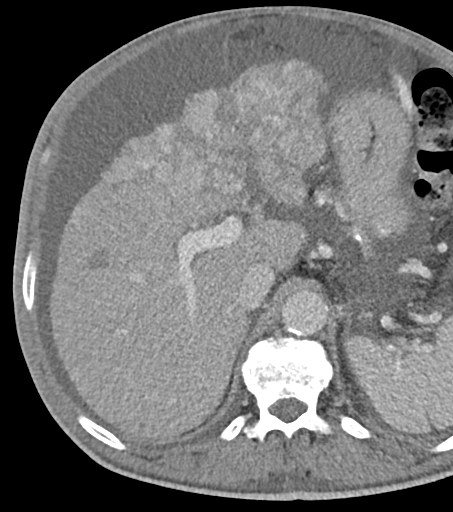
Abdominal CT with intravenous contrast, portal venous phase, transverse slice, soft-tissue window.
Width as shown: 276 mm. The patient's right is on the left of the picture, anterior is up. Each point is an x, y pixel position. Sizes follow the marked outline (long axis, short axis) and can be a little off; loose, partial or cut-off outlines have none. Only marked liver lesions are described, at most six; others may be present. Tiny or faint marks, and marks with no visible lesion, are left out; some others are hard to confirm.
Description: This slice shows at least two marked liver lesions. (1) Large mass lesion with heterogeneous enhancement in the liver, at (221, 140). (2) Hypoattenuating, poorly enhancing focal lesion, 14 by 11 mm, in the right hepatic lobe, at (99, 258). Lesion 1's values run from about 45 to 110 HU.
Summary: Multiple liver lesions in both lobes.